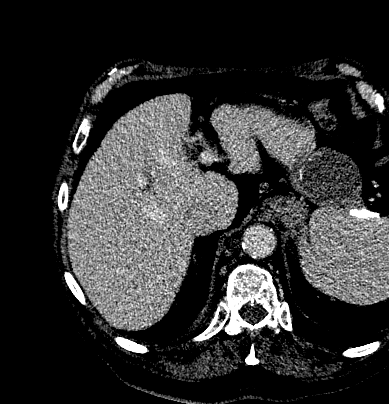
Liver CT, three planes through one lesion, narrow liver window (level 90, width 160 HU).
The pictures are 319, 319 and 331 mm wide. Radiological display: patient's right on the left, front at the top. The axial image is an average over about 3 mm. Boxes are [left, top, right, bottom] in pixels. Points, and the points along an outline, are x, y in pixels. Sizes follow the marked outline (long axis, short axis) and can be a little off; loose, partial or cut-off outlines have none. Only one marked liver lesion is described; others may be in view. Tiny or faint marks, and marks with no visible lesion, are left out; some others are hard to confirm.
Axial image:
Hypoattenuating mass in the left lobe, about 60 x 47 mm. It is hypoattenuating to the liver parenchyma by about 55 HU (45 versus 100 HU). It lies within [294, 149, 362, 207].
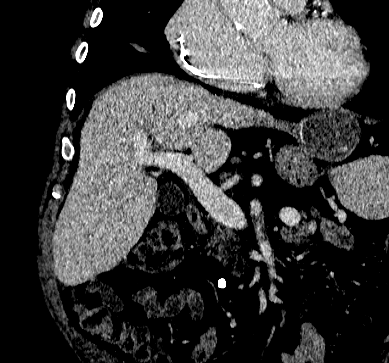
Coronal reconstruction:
56 x 41 mm. Its bounding box is [294, 111, 361, 160].
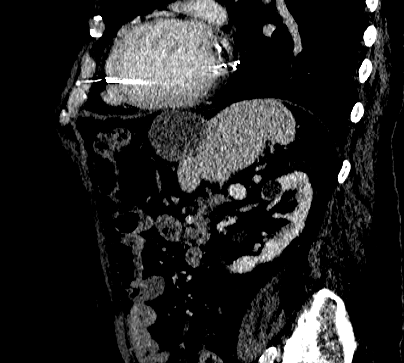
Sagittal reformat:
50 x 41 mm. Location on the image: [149, 111, 207, 160].
IMPRESSION: Hypoattenuating mass in the left lobe.